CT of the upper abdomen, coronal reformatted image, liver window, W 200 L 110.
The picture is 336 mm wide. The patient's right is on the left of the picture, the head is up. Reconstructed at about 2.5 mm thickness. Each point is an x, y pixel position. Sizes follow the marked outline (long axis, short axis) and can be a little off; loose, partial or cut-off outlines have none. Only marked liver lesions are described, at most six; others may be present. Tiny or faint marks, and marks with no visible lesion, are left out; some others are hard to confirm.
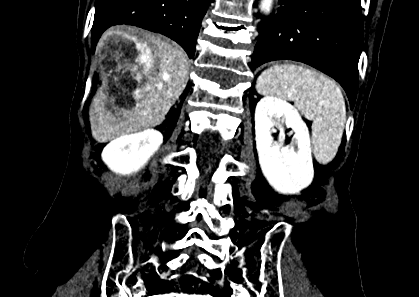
This plane shows a large hypoattenuating mass in the right hepatic lobe. It measures about 70 HU against about 130 HU in the liver around it. It is heterogeneous, ranging from about 35 to 135 HU. Position: (124, 82).